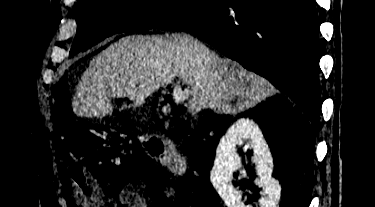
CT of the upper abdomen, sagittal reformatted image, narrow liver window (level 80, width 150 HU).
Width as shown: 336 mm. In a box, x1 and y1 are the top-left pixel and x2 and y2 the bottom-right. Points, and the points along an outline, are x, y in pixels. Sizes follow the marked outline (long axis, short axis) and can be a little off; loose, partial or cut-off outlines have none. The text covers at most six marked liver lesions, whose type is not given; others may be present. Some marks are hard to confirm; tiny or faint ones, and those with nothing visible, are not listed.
Hypoattenuating lesion in the right lobe, about 0.8 cm. It is too small to characterize. Its bounding box is x1=229 y1=99 x2=237 y2=107.